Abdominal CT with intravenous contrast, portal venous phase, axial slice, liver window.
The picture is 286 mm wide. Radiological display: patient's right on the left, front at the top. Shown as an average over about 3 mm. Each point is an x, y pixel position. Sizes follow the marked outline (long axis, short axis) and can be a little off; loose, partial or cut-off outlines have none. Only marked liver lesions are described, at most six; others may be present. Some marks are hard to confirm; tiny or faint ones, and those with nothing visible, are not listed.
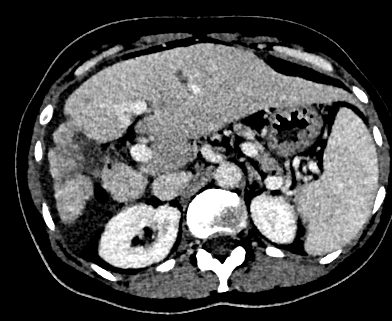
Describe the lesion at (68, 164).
Lesion in the right lobe.
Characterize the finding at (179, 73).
Hypoattenuating focal lesion in the left liver lobe, about 0.8 x 0.4 cm. At this size it is too small to characterize.